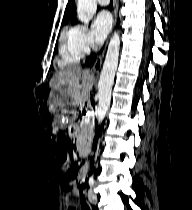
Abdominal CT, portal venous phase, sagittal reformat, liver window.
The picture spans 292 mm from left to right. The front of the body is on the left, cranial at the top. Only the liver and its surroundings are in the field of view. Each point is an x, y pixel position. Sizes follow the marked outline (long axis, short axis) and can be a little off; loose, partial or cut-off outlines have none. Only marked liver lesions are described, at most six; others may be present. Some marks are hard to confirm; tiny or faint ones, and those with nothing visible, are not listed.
{"findings": "Large lobulated hypoattenuating mass mostly in the left hepatic lobe.", "appearance": "Its attenuation is about 80 HU; the adjacent liver is about 105 HU. Its outline is notched, as when neighboring lesions touch.", "position": "(61, 100).", "impression": "Large lobulated hypoattenuating mass mostly in the left hepatic lobe."}